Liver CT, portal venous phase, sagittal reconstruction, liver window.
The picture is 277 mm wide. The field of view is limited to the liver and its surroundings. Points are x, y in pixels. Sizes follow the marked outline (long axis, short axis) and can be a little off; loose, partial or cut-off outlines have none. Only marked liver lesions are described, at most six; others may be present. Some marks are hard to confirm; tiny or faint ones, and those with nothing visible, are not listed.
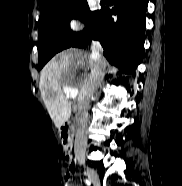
FINDINGS: This plane shows three marked areas, which belong to two liver lesions. (1a) 62 x 41 mm hypoattenuating part in the liver, at (75, 73). (2) 21 x 19 mm faintly hypoattenuating focal lesion mainly in the left lobe, at (50, 94). (1b) Hypoattenuating part, 9 x 7 mm, in the left lobe, at (57, 57). Part 1a is hypoattenuating to the liver parenchyma by about 25 HU (85 versus 110 HU).
Summary: Multiple liver lesions, up to 6.2 cm here. All are hypoattenuating to the liver.